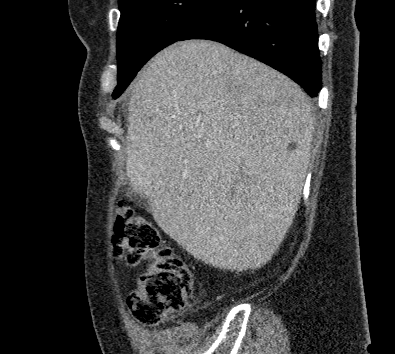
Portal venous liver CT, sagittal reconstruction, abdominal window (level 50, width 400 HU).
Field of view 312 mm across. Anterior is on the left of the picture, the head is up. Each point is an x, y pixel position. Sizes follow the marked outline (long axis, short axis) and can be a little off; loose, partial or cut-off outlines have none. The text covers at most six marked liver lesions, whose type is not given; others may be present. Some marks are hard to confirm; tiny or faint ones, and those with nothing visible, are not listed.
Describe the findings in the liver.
A hypoattenuating lesion is seen in the right lobe, posteriorly; it measures about 8 mm on this plane. It is too small to characterize.
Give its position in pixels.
It lies at (292, 146).